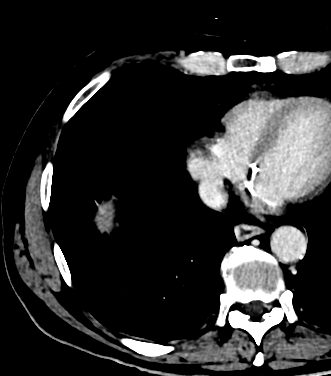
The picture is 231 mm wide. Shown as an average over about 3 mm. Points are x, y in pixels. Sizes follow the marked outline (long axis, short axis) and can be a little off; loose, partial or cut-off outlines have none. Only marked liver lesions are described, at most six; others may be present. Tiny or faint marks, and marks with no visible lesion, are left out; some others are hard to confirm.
Portal venous liver CT, axial image, liver window, W 160 L 80.
{"findings": "This slice shows a focal lesion in the right lobe. This slice passes near its upper end.", "appearance": "It is partially enhancing.", "position": "(106, 216).", "impression": "Focal lesion in the right lobe."}